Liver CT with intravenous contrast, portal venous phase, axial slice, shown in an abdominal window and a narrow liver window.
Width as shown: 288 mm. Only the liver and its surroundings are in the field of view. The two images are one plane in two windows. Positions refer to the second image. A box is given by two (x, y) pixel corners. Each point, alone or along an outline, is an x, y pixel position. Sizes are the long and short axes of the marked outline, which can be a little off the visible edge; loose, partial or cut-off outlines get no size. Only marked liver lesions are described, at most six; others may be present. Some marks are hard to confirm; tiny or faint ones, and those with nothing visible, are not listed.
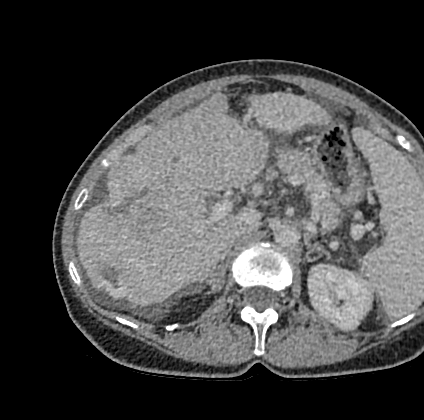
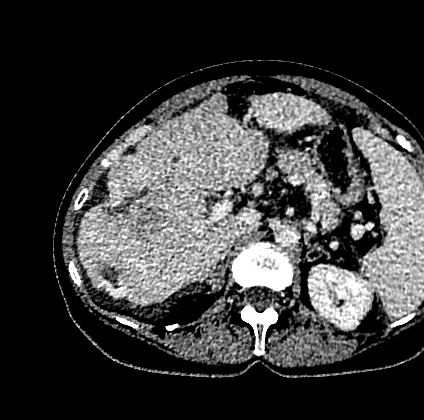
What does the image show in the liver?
This slice shows at least two marked liver lesions. (1) Hypoattenuating lesion in the right lobe, at (143, 214). It is larger on the slices above. (2) Ovoid hypoattenuating lesion, 17 x 11 mm, in the right lobe, outline (104, 263) (110, 264) (118, 271) (118, 281) (116, 284) (114, 285) (107, 281) (100, 273) (100, 268).
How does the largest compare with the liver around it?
Lesion 1 is hypoattenuating to the liver parenchyma by about 20 HU (75 versus 95 HU). It shows heterogeneous contrast enhancement, from about 40 to 105 HU.